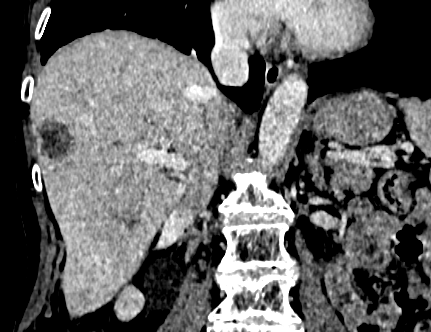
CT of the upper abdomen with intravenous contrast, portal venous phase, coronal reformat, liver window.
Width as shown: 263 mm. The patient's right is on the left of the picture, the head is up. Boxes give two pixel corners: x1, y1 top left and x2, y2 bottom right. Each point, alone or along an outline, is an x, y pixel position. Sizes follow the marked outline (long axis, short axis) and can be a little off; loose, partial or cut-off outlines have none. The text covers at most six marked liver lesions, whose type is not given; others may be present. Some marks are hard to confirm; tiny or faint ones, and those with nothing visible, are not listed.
- Findings: This plane shows two marked liver lesions. (1) 26 by 22 mm poorly enhancing, hypoattenuating lesion in the right lobe, within x1=38 y1=119 x2=73 y2=158. (2) Hypoattenuating lesion, in the right liver lobe, at (131, 222). This plane passes near its edge.
- Appearance: Lesion 1 is hypoattenuating to the liver parenchyma by about 55 HU (45 versus 100 HU).
- Impression: Two liver lesions in the right lobe, the largest 2.6 cm on this plane.